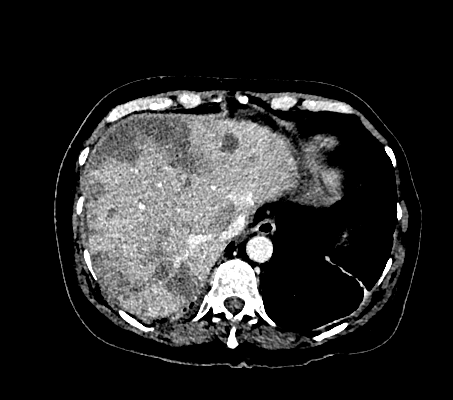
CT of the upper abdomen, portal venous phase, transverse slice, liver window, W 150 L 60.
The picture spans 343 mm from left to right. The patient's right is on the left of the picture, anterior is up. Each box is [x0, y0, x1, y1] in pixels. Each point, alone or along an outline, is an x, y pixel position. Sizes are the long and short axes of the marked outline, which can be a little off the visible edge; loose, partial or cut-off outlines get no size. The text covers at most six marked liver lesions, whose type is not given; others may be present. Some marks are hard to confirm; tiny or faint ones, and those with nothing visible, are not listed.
Description: There are eight marked areas on this slice; they are parts of three liver lesions. (1a) Poorly enhancing, hypoattenuating part, 90 x 39 mm overall, in the liver, within [91, 116, 209, 174]. (1b) Large hypoattenuating part mostly in the right hepatic lobe, at (176, 277). (1c) Hypoattenuating, poorly enhancing part, 16 x 13 mm, in the left lobe, within [221, 134, 238, 154]. (2) Hypoattenuating lesion in the liver, at (225, 215). (1d) 14 x 10 mm ovoid hypoattenuating part in the right hepatic lobe, within [88, 182, 102, 199]. (1e) Hypoattenuating part in the right hepatic lobe, toward the back, at (99, 258). Part 1a's attenuation is about 50 HU; the adjacent liver is about 80 HU. It could be a cluster of lesions or two adjacent lesions that have merged.
Conclusion: Multiple liver lesions in both lobes. All are hypoattenuating to the liver.